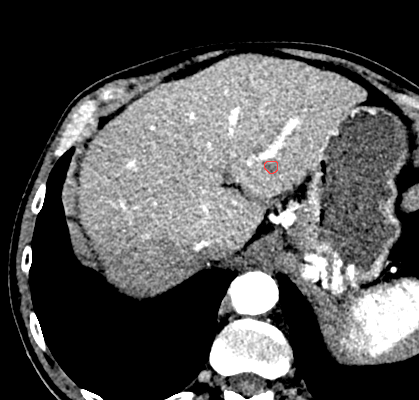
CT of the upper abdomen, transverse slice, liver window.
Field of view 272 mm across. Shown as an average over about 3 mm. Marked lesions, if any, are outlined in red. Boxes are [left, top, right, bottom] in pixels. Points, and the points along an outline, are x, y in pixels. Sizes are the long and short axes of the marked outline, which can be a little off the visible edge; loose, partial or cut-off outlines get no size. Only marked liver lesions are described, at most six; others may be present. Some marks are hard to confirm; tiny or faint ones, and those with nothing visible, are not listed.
A hypoattenuating focal lesion is seen in the left liver lobe; it measures about 8 mm on this slice.